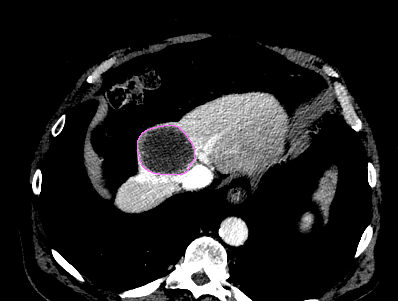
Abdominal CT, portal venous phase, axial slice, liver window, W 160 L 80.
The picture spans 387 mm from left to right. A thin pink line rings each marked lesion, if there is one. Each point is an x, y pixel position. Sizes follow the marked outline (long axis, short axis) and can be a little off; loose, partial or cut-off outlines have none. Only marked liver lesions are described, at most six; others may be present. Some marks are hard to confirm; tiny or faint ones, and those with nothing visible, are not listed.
Findings: Round poorly enhancing, hypoattenuating lesion in the liver, subcapsular, about 56 by 48 mm. Its attenuation is about 35 HU; the adjacent liver is about 125 HU.
IMPRESSION: Round poorly enhancing, hypoattenuating lesion in the liver, 5.6 cm on this slice.